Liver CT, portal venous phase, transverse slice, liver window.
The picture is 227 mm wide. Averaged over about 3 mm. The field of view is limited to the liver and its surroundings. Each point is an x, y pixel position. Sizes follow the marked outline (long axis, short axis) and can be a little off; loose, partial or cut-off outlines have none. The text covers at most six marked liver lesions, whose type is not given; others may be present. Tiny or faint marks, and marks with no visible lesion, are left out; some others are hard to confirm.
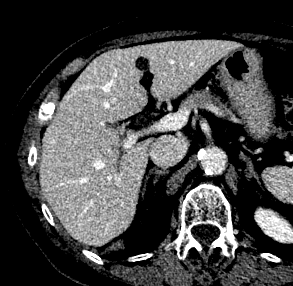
There is a round hypoattenuating lesion in the liver, measuring about 12 x 11 mm. Its attenuation is about 10 HU; the adjacent liver is about 125 HU. It is well circumscribed. Location on the image: (141, 63).